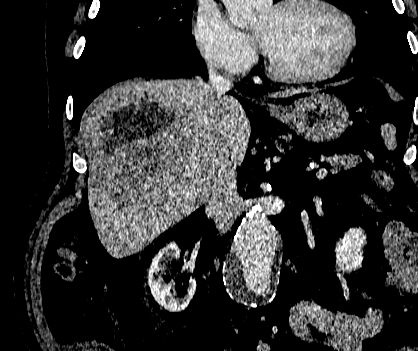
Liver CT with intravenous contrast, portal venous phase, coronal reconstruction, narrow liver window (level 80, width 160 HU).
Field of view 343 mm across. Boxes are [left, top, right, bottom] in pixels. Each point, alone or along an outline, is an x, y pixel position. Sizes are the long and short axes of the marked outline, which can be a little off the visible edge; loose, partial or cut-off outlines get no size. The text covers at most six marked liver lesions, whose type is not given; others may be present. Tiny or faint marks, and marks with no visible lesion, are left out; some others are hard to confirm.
{"findings": "Large hypoattenuating mass lesion mostly in the right hepatic lobe.", "appearance": "Its attenuation is about 60 HU; the adjacent liver is about 85 HU. It enhances only in part, measuring from about 10 to 95 HU.", "position": "(138, 142).", "impression": "Large hypoattenuating mass lesion mostly in the right hepatic lobe."}